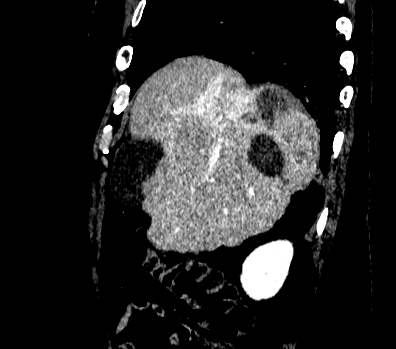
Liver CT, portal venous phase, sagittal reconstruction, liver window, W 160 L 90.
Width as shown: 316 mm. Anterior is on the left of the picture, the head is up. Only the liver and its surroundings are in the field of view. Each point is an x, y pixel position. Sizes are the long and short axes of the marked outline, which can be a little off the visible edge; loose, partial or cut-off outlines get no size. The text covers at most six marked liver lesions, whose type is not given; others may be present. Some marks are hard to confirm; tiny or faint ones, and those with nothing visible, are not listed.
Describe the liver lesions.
This plane shows three marked liver lesions. (1) 3.8 x 2.7 cm oval hypoattenuating mass in the right liver lobe, posteriorly, at (265, 155). (2) Hypoattenuating, poorly enhancing mass in the right lobe, posteriorly, at (271, 104). (3) Hypoattenuating mass lesion in the right lobe, at (192, 135).
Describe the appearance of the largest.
Lesion 1's attenuation is about 30 HU; the adjacent liver is about 105 HU. It is well circumscribed.